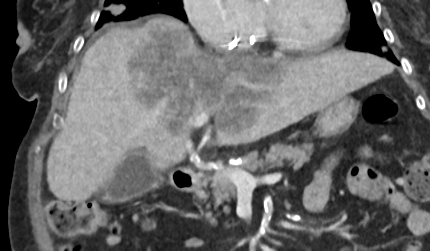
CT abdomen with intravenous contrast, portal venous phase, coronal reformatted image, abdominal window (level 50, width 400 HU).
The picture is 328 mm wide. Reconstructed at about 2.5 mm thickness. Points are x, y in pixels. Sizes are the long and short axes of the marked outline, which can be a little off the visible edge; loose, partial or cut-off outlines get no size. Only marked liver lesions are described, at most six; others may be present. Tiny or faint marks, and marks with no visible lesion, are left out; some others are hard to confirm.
On this image: There is a large lobulated hypoattenuating mass lesion in the liver. Its attenuation is about 55 HU; the adjacent liver is about 115 HU. It enhances only in part, measuring from about 35 to 95 HU. It may consist of adjoining lesions. Location on the image: (169, 73).
Conclusion: Large lobulated hypoattenuating mass lesion in the liver.